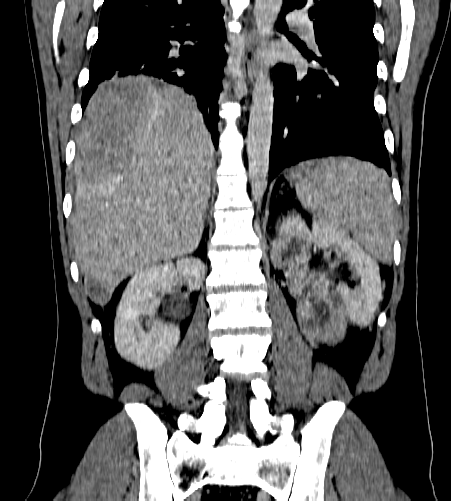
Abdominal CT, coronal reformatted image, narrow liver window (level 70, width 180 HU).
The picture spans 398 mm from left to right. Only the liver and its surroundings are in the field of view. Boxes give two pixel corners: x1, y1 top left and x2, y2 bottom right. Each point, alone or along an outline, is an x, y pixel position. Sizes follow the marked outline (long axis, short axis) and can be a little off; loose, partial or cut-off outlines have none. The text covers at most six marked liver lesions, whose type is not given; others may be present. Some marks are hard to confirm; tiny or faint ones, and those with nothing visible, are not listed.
On this image: Two marked liver lesions are seen on this plane. (1) Large hypoattenuating lesion in the right hepatic lobe, subcapsular, at (105, 146). (2) 2.5 x 1.8 cm oval hypoattenuating lesion in the right liver lobe, subcapsular, outline 88,279 96,279 97,281 101,281 102,283 107,285 109,290 109,296 106,300 95,300 88,294 86,289 86,283. Lesion 1 measures about 65 HU against about 85 HU in the liver around it.
Conclusion: Multiple liver lesions in the right lobe.